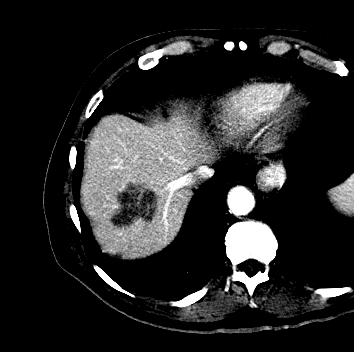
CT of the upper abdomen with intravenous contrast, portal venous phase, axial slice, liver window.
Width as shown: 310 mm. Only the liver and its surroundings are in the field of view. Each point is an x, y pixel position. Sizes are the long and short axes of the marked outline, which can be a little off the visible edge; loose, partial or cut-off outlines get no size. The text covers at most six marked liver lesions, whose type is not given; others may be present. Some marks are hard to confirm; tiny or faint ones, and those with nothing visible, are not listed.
{"findings": "Hypoattenuating, poorly enhancing mass lesion in the right lobe, about 46 x 36 mm.", "appearance": "It measures about 50 HU against about 120 HU in the liver around it.", "impression": "Hypoattenuating, poorly enhancing mass lesion, 4.6 cm, in the right lobe."}